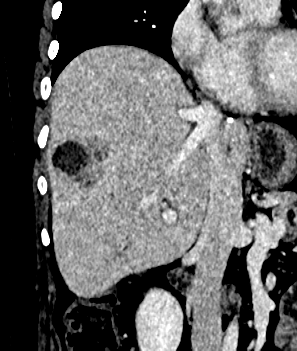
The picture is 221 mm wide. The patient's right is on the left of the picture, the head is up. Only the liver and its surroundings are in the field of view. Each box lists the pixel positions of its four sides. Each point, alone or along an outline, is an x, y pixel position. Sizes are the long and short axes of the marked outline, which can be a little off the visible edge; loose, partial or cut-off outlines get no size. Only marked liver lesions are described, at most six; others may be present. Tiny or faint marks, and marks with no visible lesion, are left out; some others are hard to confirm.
Portal venous liver CT, coronal reformatted image, narrow liver window (level 90, width 150 HU).
- Findings: This plane shows a hypoattenuating mass in the right hepatic lobe.
- Appearance: It is hypoattenuating to the liver parenchyma by about 70 HU (40 versus 110 HU). It is partially enhancing, ranging from about 20 to 95 HU. Its margin is well defined.
- Position: It lies at (80, 161).
- Impression: Hypoattenuating mass in the right hepatic lobe on this plane.